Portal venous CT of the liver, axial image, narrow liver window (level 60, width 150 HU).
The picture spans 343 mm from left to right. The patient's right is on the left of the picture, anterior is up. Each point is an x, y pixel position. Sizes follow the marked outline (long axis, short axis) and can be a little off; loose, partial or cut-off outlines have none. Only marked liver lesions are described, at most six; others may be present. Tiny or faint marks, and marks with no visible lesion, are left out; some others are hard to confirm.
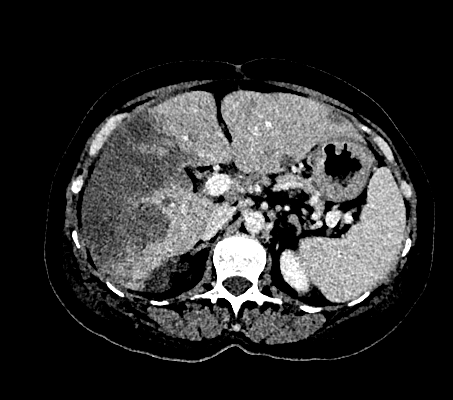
- Findings: This slice shows at least three marked liver lesions. (1) Lobulated poorly enhancing, hypoattenuating mass lesion, 130 x 70 mm overall, mainly in the right lobe, at (118, 223). (2) Rounded hypoattenuating focal lesion, 12 x 11 mm, in the left lobe, at (287, 162). (3) 11 x 9 mm hypoattenuating lesion in the left hepatic lobe, at (334, 116).
- Appearance: Lesion 1's attenuation is about 35 HU; the adjacent liver is about 75 HU. It could be a cluster of lesions or two adjacent lesions that have merged.
- Impression: Multiple liver lesions in both lobes, up to 13.0 cm here. All are hypoattenuating to the liver.